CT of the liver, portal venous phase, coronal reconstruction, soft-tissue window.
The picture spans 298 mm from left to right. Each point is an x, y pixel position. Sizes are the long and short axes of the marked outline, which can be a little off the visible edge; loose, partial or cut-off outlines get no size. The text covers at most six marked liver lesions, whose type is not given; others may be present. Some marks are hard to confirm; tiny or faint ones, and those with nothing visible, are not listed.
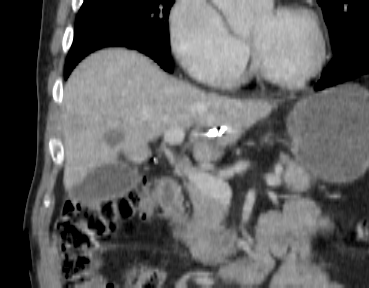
- Findings: There is a hypoattenuating focal lesion in the right hepatic lobe, measuring about 18 by 16 mm.
- Appearance: It measures about 25 HU against about 80 HU in the liver around it. Its margin is well defined.
- Impression: Hypoattenuating focal lesion in the right hepatic lobe, up to 1.8 cm here.